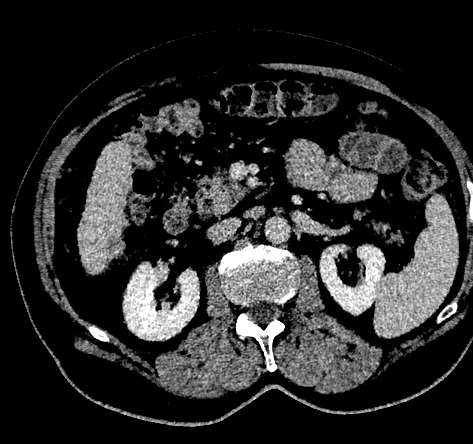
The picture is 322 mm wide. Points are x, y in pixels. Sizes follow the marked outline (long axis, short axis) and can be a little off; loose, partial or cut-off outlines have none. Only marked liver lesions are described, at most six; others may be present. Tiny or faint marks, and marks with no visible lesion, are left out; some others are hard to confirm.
Abdominal CT, portal venous phase, transverse slice, liver window.
On this image: A rounded hypoattenuating, poorly enhancing focal lesion is seen in the right hepatic lobe. This slice passes near its lower end. Its attenuation is about 50 HU; the adjacent liver is about 80 HU. Location on the image: (112, 245).
Conclusion: Rounded hypoattenuating, poorly enhancing focal lesion in the right hepatic lobe on this slice.